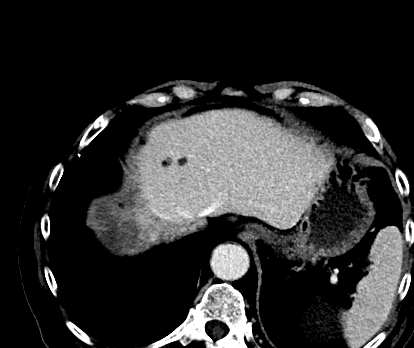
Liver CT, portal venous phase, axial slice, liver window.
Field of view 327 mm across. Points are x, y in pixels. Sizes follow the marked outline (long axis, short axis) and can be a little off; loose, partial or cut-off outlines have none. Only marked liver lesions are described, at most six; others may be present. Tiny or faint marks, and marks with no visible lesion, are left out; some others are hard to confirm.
Description: This slice shows three marked liver lesions. (1) Poorly enhancing, hypoattenuating mass, in the liver, at (111, 210). (2) 8 by 6 mm hypoattenuating lesion in the liver, at (165, 163). (3) Hypoattenuating lesion, 8 mm, in the liver, at (182, 161). At this size, lesion 3 is too small to characterize. Lesion 1's attenuation is about 50 HU; the adjacent liver is about 105 HU.
Summary: Multiple liver lesions. All are hypoattenuating to the liver.